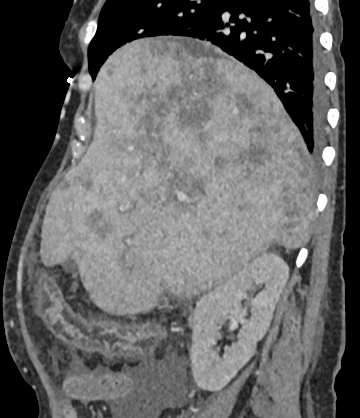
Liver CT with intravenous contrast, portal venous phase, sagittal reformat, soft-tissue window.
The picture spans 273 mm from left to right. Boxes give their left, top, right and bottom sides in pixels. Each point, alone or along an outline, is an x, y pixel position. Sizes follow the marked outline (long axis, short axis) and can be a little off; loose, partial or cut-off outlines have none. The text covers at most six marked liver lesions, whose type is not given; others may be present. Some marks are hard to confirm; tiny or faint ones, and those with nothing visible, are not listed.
FINDINGS: This plane shows at least 12 marked areas, which belong to at least four liver lesions. (1a) Large hypoattenuating part in the liver, at (200, 81). (1b) Large lobulated hypoattenuating part in the right lobe, at (261, 144). (1c) Lobulated hypoattenuating part, in the right lobe, at (193, 186). (1d) 26 by 17 mm hypoattenuating part in the liver, outline (96, 210) (102, 212) (104, 217) (110, 220) (115, 226) (114, 233) (109, 235) (106, 239) (98, 238) (85, 223) (85, 216) (90, 212). (2) Hypoattenuating lesion in the liver, at (129, 259). (1e) Hypoattenuating part, in the right lobe, toward the back, at (291, 208). Part 1a measures about 60 HU against about 100 HU in the liver around it. It enhances only in part, measuring from about 35 to 90 HU. It could be a cluster of lesions or two adjacent lesions that have merged.
Summary: Multiple liver lesions. All are hypoattenuating to the liver.